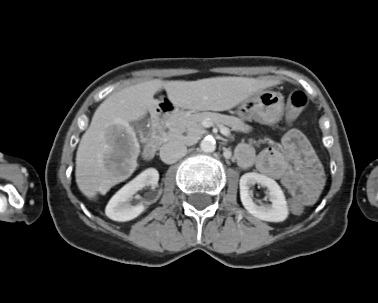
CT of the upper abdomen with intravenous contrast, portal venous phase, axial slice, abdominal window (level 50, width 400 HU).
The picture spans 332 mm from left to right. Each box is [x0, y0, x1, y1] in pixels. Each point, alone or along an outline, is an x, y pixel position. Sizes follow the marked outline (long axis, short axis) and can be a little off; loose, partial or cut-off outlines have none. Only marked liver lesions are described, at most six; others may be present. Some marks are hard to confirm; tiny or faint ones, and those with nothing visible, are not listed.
Description: There is a hypoattenuating lesion in the right hepatic lobe, measuring about 4.8 x 2.7 cm. It is hypoattenuating to the liver parenchyma by about 45 HU (65 versus 110 HU). It lies within [103, 126, 134, 179].
IMPRESSION: Hypoattenuating lesion, 4.8 cm, in the right hepatic lobe.